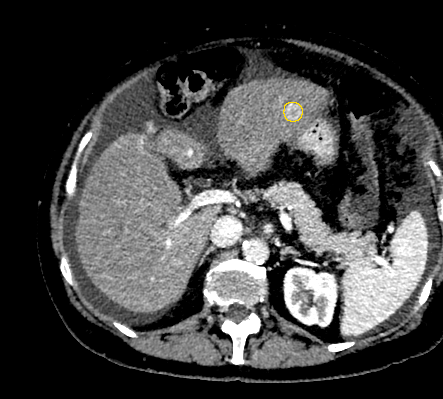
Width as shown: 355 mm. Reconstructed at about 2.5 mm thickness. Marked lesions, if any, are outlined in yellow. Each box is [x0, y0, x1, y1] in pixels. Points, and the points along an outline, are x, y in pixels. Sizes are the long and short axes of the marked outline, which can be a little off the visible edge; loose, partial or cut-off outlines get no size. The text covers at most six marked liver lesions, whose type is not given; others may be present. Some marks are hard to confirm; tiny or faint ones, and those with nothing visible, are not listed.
Abdominal CT, axial slice, liver window.
{"findings": "This slice shows a rounded hyperattenuating focal lesion in the left hepatic lobe, about 15 x 14 mm.", "appearance": "Its attenuation is about 100 HU; the adjacent liver is about 60 HU.", "impression": "Rounded hyperattenuating focal lesion in the left hepatic lobe, up to 1.5 cm here."}